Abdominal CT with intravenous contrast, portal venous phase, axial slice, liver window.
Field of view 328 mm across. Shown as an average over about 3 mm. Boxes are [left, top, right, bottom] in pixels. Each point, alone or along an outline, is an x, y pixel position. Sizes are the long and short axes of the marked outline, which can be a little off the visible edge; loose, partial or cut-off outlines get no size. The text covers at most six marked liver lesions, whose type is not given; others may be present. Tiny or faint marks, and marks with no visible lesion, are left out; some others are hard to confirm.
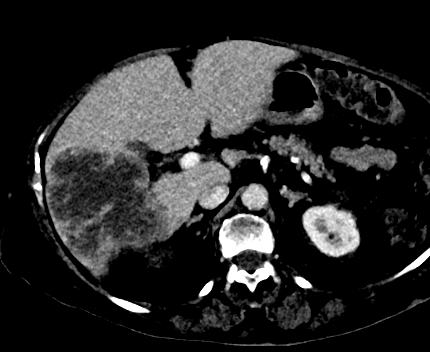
Description: There is a large hypoattenuating lesion in the right hepatic lobe. This slice passes near its lower end. It is hypoattenuating to the liver parenchyma by about 65 HU (45 versus 110 HU). It is partially enhancing, ranging from about 30 to 85 HU. Position: (102, 199).
Impression: Large hypoattenuating lesion in the right hepatic lobe.